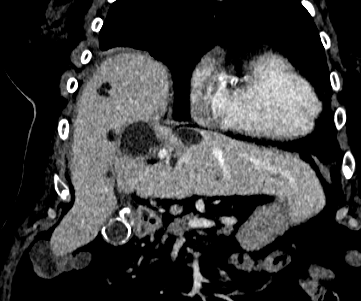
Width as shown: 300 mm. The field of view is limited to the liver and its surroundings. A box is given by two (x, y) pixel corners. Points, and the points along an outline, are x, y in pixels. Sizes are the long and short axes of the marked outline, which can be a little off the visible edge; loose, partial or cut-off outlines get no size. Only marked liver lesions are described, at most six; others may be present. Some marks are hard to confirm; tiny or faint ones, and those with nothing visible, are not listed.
CT of the upper abdomen with intravenous contrast, portal venous phase, coronal reformat, liver window, W 180 L 80.
- Findings: This plane shows five marked areas, which belong to four liver lesions. (1a) 34 by 28 mm hypoattenuating part in the liver, outline (135, 122) (150, 123) (150, 129) (154, 131) (154, 139) (152, 145) (147, 149) (146, 153) (140, 154) (138, 158) (129, 157) (126, 153) (119, 150) (121, 131) (124, 129) (125, 126). (2) Hypoattenuating lesion, 22 by 16 mm, in the left liver lobe, outline (180, 128) (188, 128) (198, 131) (201, 136) (201, 139) (196, 144) (190, 146) (184, 146) (177, 139) (176, 136) (176, 131). (3) 12 by 10 mm hypoattenuating lesion in the liver, outline (103, 83) (108, 83) (110, 86) (110, 91) (108, 95) (101, 95) (98, 92) (98, 89). (1b) Hypoattenuating part, 10 by 8 mm, in the liver, outline (110, 130) (112, 130) (117, 135) (116, 140) (109, 140) (107, 138) (108, 131). (4) Hypoattenuating lesion in the liver, at (109, 174). This plane passes near its edge.
- Appearance: Part 1a measures about 15 HU against about 85 HU in the liver around it.
- Impression: Multiple liver lesions, up to 3.4 cm here. All are hypoattenuating to the liver.